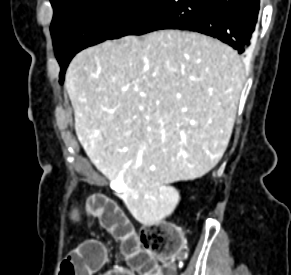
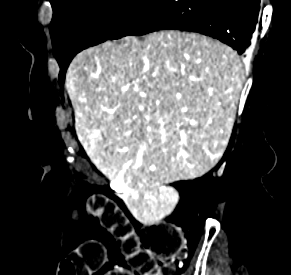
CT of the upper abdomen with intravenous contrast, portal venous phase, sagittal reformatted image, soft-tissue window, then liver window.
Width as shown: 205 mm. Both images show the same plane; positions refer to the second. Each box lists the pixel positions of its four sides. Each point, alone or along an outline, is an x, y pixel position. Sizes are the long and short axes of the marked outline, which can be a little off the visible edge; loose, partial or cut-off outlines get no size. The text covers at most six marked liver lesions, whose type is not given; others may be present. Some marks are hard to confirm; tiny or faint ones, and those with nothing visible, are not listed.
Findings: A markedly hyperattenuating lesion is seen in the right hepatic lobe, abutting the liver capsule; it measures about 1.3 x 0.8 cm on this plane. A markedly hyperattenuating focus of over 300 HU lies within it at (118, 185). Its edge follows (110, 180) (121, 180) (125, 186) (125, 189) (116, 190) (110, 188).
Summary: Markedly hyperattenuating lesion in the right hepatic lobe, 1.3 cm on this plane.